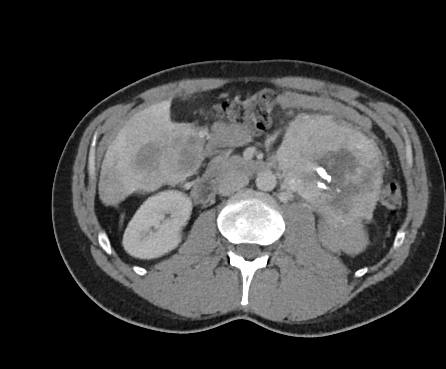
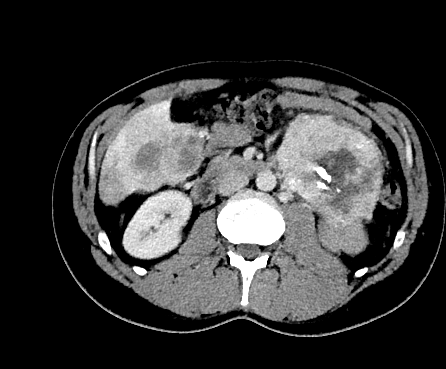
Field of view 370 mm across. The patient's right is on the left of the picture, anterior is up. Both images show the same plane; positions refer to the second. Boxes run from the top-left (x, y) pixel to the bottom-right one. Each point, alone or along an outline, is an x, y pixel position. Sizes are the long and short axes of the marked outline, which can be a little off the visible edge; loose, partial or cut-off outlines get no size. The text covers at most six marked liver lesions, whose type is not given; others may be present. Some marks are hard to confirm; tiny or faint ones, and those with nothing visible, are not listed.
Abdominal CT, portal venous phase, transverse slice, soft-tissue window, then liver window.
Findings: This slice shows two marked liver lesions. (1) Lesion, mostly in the right hepatic lobe, at (179, 152). (2) Lesion in the right liver lobe, at (111, 183). It is larger on the slices above. Lesion 1's outline is notched, as when neighboring lesions touch.
Summary: Multiple liver lesions in the right lobe.